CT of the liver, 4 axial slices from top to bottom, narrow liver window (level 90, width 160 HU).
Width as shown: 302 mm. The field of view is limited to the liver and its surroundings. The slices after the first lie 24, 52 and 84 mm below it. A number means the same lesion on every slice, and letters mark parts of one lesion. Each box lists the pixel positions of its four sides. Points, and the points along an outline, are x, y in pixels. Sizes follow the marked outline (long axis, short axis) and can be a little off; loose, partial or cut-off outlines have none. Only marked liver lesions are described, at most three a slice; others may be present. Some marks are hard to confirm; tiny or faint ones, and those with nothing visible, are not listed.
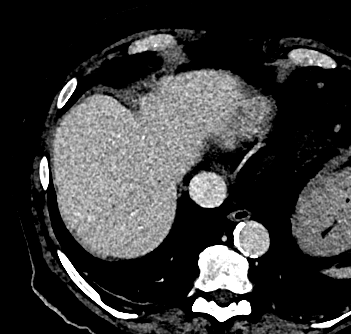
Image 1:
(1) There is a rounded heterogeneous mass in the left lobe. It is larger on the slices below. It lies at (243, 123).
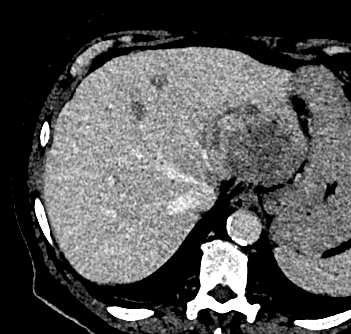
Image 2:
At least three marked liver lesions are seen on this slice. (1) Large hypoattenuating mass in the left lobe, at (251, 143). (2) 17 by 13 mm hypoattenuating lesion in the liver, within left=130, top=101, right=145, bottom=119. (3) Rounded hypoattenuating lesion, 14 by 12 mm, in the left liver lobe, within left=151, top=75, right=167, bottom=88. Lesion 1 is hypoattenuating to the liver parenchyma by about 30 HU (70 versus 100 HU).
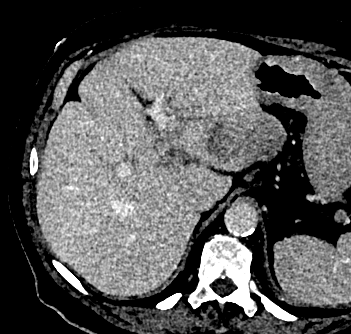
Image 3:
Two marked liver lesions are seen on this slice. (1) 69 by 40 mm oval hypoattenuating mass lesion in the left liver lobe, subcapsular, within left=206, top=116, right=284, bottom=164. (4) Hypoattenuating lesion, in the liver, at (173, 159). Lesion 1 measures about 80 HU against about 100 HU in the liver around it.
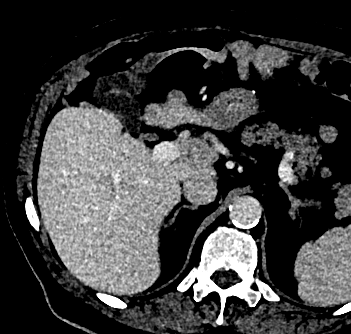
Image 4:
(5) Hypoattenuating lesion in the left hepatic lobe. Position: (176, 96).
Conclusion: Five marked liver lesions are seen on these slices.